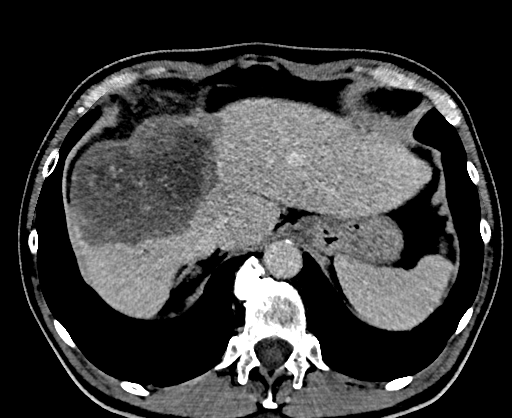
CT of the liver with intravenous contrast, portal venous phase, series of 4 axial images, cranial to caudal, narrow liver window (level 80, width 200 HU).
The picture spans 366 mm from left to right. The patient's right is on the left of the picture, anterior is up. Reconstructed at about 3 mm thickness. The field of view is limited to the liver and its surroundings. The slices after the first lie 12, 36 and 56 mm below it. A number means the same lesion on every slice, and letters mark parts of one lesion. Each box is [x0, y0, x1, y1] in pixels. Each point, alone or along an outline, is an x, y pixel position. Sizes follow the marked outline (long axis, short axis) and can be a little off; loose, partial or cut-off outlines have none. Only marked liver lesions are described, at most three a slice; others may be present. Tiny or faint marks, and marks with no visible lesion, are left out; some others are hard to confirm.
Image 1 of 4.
(1) An oval hypoattenuating, poorly enhancing lesion is seen mainly in the right lobe; it measures about 117 x 84 mm on this slice. It measures about 45 HU against about 95 HU in the liver around it. Location on the image: [70, 117, 217, 245].
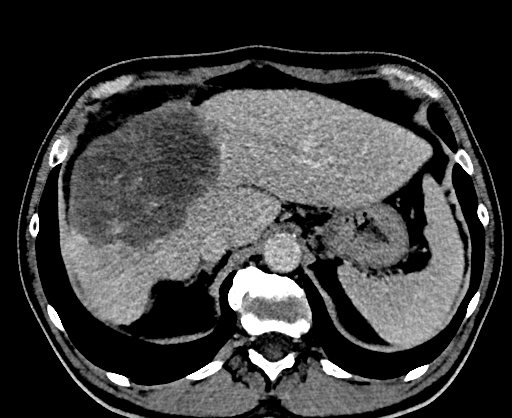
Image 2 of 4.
(1) Ovoid hypoattenuating, poorly enhancing mass mostly in the right hepatic lobe, abutting the liver capsule, about 121 x 86 mm. It measures about 40 HU against about 90 HU in the liver around it. Location on the image: [69, 107, 218, 247].
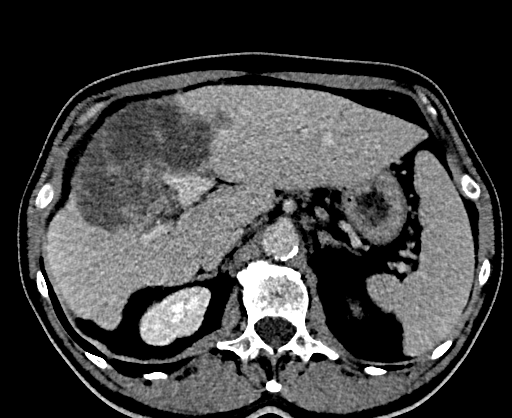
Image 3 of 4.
This slice shows two marked liver lesions. (1) 113 x 74 mm hypoattenuating, poorly enhancing lesion mainly in the right lobe, within [75, 102, 211, 231]. (2) 12 x 11 mm round hypoattenuating lesion in the left lobe, within [213, 112, 229, 127]. Lesion 1 is hypoattenuating to the liver parenchyma by about 50 HU (45 versus 95 HU).
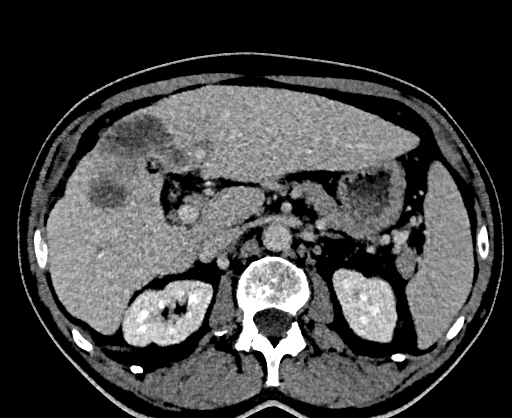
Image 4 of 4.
(1) A large hypoattenuating, poorly enhancing mass lesion is seen mainly in the right lobe. This slice passes near its lower end. Its attenuation is about 50 HU; the adjacent liver is about 95 HU. It could be a cluster of lesions or two adjacent lesions that have merged. Location on the image: (127, 143).
IMPRESSION: These slices show two marked liver lesions in both lobes. The largest has a longest axial diameter of 122 mm over all slices, spans 115 mm from top to bottom and holds about 540 mL.